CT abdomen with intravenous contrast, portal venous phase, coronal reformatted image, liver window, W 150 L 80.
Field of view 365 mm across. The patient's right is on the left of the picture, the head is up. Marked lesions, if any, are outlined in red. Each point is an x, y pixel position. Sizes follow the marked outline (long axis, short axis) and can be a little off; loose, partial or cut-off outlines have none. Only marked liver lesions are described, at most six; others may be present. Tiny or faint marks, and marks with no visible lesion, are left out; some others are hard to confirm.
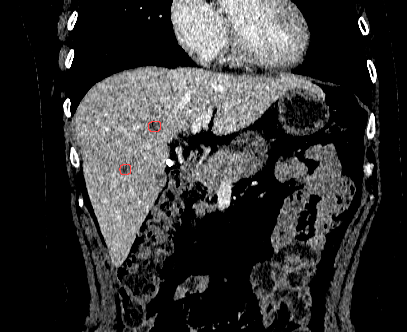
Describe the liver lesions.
This plane shows two marked liver lesions. (1) Hypoattenuating, poorly enhancing focal lesion, 10 x 9 mm, in the liver, at (154, 126). (2) Hypoattenuating lesion, 9 mm, in the right liver lobe, at (125, 169). At this size, lesion 2 is too small to characterize.
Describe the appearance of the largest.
Lesion 1's attenuation is about 50 HU; the adjacent liver is about 90 HU.